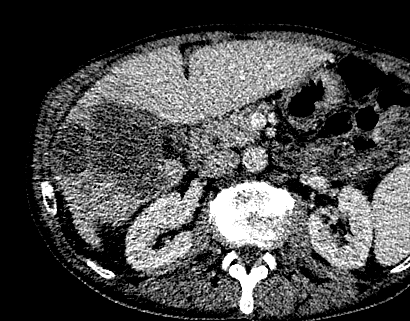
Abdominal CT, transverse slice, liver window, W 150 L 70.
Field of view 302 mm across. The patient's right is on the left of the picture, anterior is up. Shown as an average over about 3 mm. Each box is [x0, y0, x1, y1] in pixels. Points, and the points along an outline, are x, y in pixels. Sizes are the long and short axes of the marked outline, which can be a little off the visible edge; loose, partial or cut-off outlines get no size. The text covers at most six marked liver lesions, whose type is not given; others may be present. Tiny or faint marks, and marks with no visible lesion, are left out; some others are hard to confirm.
On this image: A hypoattenuating mass lesion is seen in the right hepatic lobe; it measures about 93 by 64 mm on this slice. It measures about 35 HU against about 80 HU in the liver around it. Its bounding box is [47, 99, 167, 199].
Conclusion: Hypoattenuating mass lesion in the right hepatic lobe, up to 9.3 cm here.